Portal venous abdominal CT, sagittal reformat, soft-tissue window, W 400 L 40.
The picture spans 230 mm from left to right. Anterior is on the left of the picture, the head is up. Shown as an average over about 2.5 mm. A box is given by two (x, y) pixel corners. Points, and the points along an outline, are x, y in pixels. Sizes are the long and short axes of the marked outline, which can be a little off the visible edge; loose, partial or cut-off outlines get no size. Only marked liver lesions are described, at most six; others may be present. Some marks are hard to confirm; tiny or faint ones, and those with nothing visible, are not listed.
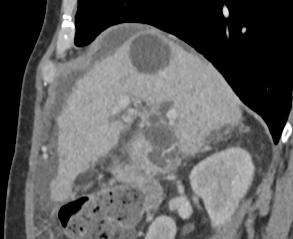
Findings: This plane shows a rounded hypoattenuating focal lesion in the liver, about 3.3 x 3.1 cm. It measures about 10 HU against about 90 HU in the liver around it. Its margin is well defined. Location on the image: (130, 33)-(169, 73).
IMPRESSION: Rounded hypoattenuating focal lesion, 3.3 cm, in the liver.